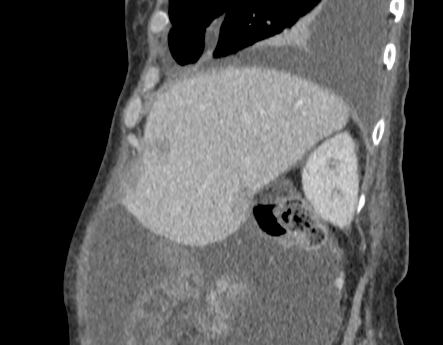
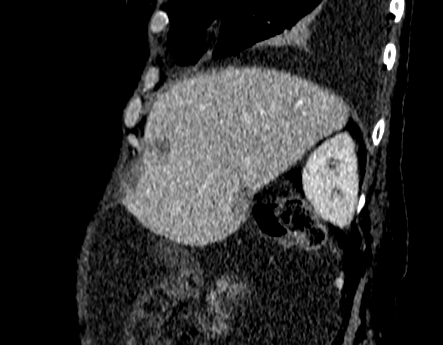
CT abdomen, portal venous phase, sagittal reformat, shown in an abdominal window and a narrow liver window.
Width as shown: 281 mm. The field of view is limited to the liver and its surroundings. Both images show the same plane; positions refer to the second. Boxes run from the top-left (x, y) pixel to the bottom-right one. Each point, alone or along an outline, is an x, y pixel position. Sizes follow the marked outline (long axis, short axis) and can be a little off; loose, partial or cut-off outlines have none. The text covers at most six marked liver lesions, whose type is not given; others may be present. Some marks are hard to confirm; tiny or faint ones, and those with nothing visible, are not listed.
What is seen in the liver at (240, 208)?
Hypoattenuating focal lesion in the right liver lobe. It is hypoattenuating to the liver parenchyma by about 25 HU (80 versus 105 HU).
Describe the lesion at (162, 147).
Hypoattenuating focal lesion in the liver, about 1.4 x 1.1 cm. It is hypoattenuating to the liver parenchyma by about 35 HU (70 versus 105 HU).